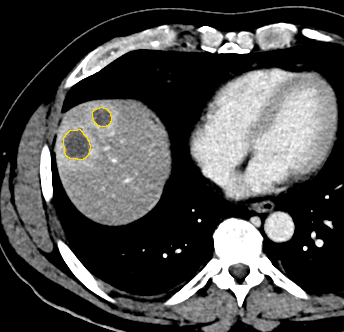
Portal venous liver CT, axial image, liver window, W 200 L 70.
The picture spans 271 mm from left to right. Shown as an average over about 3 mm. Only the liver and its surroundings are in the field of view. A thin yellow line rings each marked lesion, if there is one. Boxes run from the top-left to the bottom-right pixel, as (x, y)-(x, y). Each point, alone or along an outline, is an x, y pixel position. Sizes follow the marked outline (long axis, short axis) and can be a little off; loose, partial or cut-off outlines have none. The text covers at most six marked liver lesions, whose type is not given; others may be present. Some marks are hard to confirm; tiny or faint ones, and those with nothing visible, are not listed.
{"findings": "Two marked liver lesions are seen on this slice. (1) Round poorly enhancing, hypoattenuating lesion, 2.4 x 2.0 cm, in the right hepatic lobe, at (76, 144). (2) Poorly enhancing, hypoattenuating lesion, 1.5 x 1.3 cm, in the right lobe, at (101, 116).", "appearance": "Lesion 1 is hypoattenuating to the liver parenchyma by about 60 HU (45 versus 105 HU). It is well circumscribed.", "impression": "Two liver lesions in the right lobe, the largest 2.4 cm on this slice."}